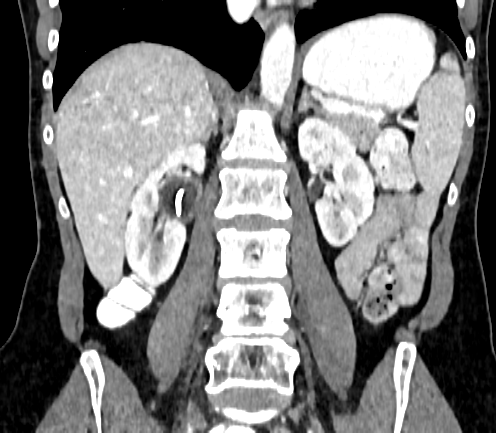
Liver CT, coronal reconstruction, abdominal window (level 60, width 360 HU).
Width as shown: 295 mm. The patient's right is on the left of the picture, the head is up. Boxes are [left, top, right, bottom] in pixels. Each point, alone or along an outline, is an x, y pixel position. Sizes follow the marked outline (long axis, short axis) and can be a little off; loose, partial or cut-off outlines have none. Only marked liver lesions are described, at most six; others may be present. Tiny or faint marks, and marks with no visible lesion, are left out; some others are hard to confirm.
No liver lesion is outlined on this plane. Liver attenuation is about 155 HU.